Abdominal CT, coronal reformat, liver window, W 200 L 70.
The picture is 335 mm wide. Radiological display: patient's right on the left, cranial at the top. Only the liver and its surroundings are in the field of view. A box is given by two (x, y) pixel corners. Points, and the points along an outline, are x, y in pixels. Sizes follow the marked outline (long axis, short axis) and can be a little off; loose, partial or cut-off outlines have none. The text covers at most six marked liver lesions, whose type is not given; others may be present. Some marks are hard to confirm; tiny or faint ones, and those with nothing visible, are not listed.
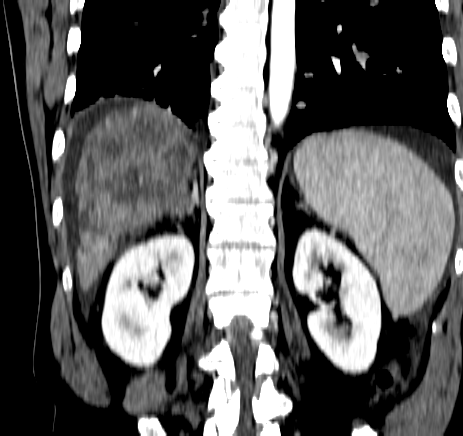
On this image: Large heterogeneous lesion in the right lobe. It lies at (125, 182).
IMPRESSION: Large heterogeneous lesion in the right lobe.